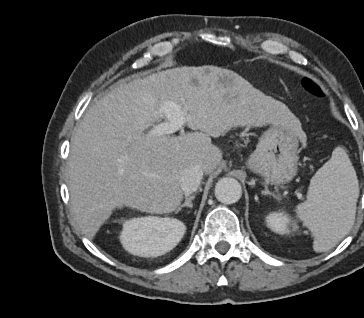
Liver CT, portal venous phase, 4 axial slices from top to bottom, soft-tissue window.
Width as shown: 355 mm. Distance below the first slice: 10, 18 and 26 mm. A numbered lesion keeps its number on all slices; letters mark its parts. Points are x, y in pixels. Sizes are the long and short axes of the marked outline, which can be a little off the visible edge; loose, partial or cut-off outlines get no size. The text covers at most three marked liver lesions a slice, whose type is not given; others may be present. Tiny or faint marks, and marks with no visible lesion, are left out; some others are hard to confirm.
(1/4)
Three focal liver lesions are marked on this slice. (1) Hypoattenuating lesion in the left hepatic lobe, 3.0 x 1.6 cm overall, at (226, 80). (2) Rounded hypoattenuating lesion, 1.0 x 0.8 cm, in the left hepatic lobe, at (194, 82). (3) Hypoattenuating focal lesion, 0.6 cm, in the left lobe, at (206, 71). At this size, lesion 3 is too small to characterize. Lesion 1 measures about 55 HU against about 85 HU in the liver around it. It may consist of adjoining lesions.
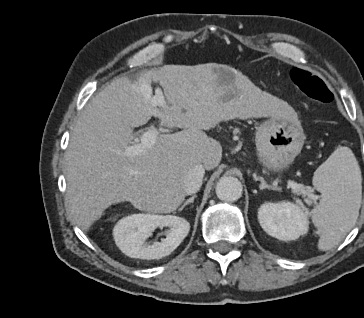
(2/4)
This slice shows two marked liver lesions. (1) Oval poorly enhancing, hypoattenuating mass, 3.8 x 2.3 cm, in the left hepatic lobe, at (224, 78). (4) 0.5 cm hypoattenuating focal lesion in the liver, at (183, 110). At this size, lesion 4 is too small to characterize. Lesion 1 measures about 40 HU against about 80 HU in the liver around it.
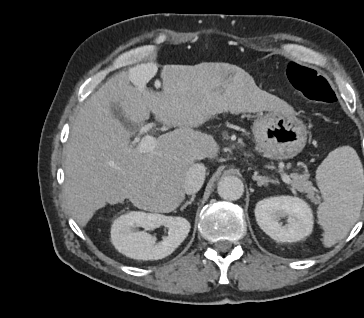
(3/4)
(1) Faintly hypoattenuating lesion in the left liver lobe. It is hypoattenuating to the liver parenchyma by about 15 HU (70 versus 85 HU). Position: (223, 75).
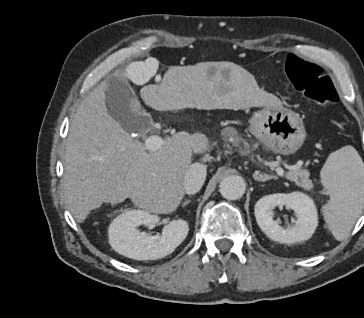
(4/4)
(1) A hypoattenuating lesion is seen in the left liver lobe; it measures about 3.4 x 2.4 cm on this slice. It is hypoattenuating to the liver parenchyma by about 25 HU (60 versus 85 HU).
IMPRESSION: These slices show four marked liver lesions.